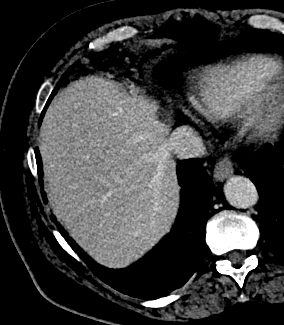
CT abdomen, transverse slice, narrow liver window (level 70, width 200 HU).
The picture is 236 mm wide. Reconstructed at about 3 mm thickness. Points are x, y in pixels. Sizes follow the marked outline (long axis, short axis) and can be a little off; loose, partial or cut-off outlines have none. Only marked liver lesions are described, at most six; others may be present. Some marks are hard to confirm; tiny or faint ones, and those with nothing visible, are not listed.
A hypoattenuating lesion is seen in the liver; it measures about 1.4 x 1.2 cm on this slice. It is hypoattenuating to the liver parenchyma by about 70 HU (15 versus 85 HU). It lies at (163, 115).